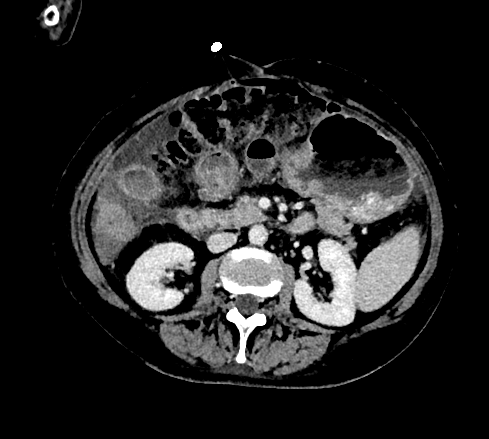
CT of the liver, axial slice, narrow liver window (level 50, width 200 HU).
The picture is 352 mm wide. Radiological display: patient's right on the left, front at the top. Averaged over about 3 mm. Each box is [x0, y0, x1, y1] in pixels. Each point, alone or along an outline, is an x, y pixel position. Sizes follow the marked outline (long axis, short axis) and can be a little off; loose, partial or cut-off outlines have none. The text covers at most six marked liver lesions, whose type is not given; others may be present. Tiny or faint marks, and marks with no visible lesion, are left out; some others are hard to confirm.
Description: This slice shows an almost isoattenuating mass in the right liver lobe. It is larger on the slices above. It measures about 40 HU against about 45 HU in the liver around it. Its outline is notched, as when neighboring lesions touch. Location on the image: (109, 243).
Impression: Almost isoattenuating mass in the right liver lobe on this slice.